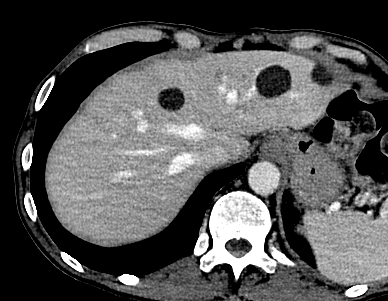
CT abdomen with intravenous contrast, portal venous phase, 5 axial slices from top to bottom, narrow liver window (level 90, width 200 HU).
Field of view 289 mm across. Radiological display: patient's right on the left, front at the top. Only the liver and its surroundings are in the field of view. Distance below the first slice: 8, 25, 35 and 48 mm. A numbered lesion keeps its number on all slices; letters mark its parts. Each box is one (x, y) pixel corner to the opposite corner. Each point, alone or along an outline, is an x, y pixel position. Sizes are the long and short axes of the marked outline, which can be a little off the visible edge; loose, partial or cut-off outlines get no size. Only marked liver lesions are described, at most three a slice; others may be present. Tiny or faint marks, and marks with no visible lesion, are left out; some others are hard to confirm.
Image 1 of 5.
This slice shows three marked liver lesions. (1) 2.7 x 2.2 cm hypoattenuating focal lesion in the left liver lobe, within (257, 66) to (289, 97). (2) Hypoattenuating focal lesion, 1.8 x 1.7 cm, in the liver, within (159, 88) to (182, 109). (3) 1.6 x 1.4 cm hypoattenuating focal lesion in the left lobe, within (312, 65) to (330, 85). Lesion 1's attenuation is about 10 HU; the adjacent liver is about 115 HU. It is well circumscribed.
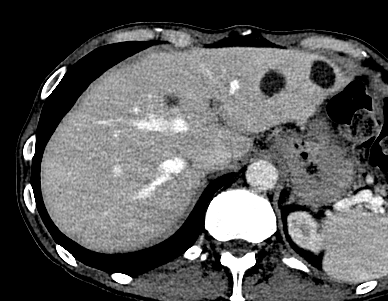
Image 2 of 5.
Three focal liver lesions are marked on this slice. (3) 2.4 x 2.1 cm rounded hypoattenuating lesion in the left lobe, within (309, 60) to (336, 88). (1) Hypoattenuating lesion, 2.1 x 1.7 cm, in the left hepatic lobe, within (260, 70) to (285, 96). (2) Round poorly enhancing, hypoattenuating lesion in the liver, at (171, 100). It is larger on the slices above. Lesion 3 is hypoattenuating to the liver parenchyma by about 95 HU (10 versus 105 HU). Its margin is well defined.
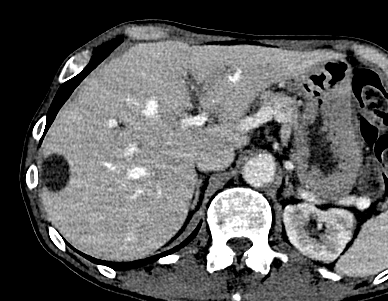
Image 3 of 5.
(4) This slice shows a hypoattenuating lesion in the right hepatic lobe, about 2.7 x 2.2 cm. It measures about 15 HU against about 110 HU in the liver around it. It is well circumscribed. Position: (40, 155) to (68, 190).
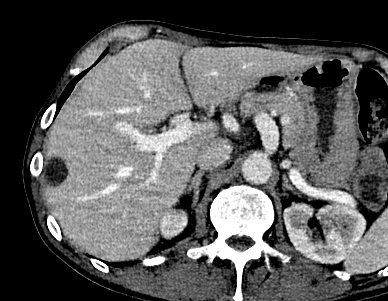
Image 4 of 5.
(4) This slice shows a hypoattenuating lesion in the right liver lobe, about 2.1 x 1.8 cm. It is hypoattenuating to the liver parenchyma by about 95 HU (15 versus 110 HU). Its margin is well defined. It lies within (43, 158) to (67, 185).
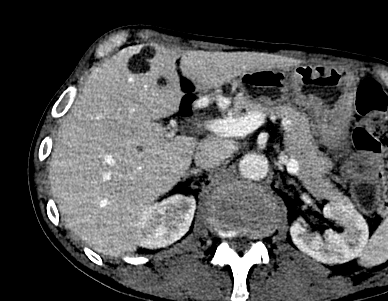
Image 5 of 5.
Three marked liver lesions are seen on this slice. (5) Hypoattenuating focal lesion, 2.4 x 1.6 cm, in the liver, within (128, 46) to (154, 72). (6) Hypoattenuating lesion, 0.7 cm, in the liver, within (158, 77) to (166, 85). (7) Hypoattenuating focal lesion, 0.5 cm, in the right hepatic lobe, within (137, 146) to (143, 150). At this size, lesion 7 is too small to characterize. Lesion 5's attenuation is about 10 HU; the adjacent liver is about 110 HU. It is well circumscribed.
IMPRESSION: Seven marked liver lesions are seen on these slices in both lobes. The largest is 2.2 x 2.8 x 3.0 cm in extent (transverse x anteroposterior x craniocaudal), about 9.2 mL.